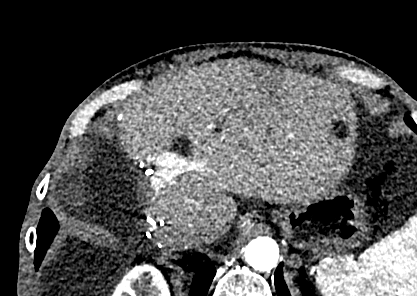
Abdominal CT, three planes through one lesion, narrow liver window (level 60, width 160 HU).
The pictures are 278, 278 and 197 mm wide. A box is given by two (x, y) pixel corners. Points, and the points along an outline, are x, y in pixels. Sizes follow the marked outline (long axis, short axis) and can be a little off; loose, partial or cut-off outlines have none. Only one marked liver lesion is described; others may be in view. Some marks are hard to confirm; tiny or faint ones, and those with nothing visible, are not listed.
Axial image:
There is a hypoattenuating focal lesion in the liver, measuring about 14 x 11 mm. Its attenuation is about 0 HU; the adjacent liver is about 70 HU. Its margin is well defined. It lies within (331, 121)-(348, 139).
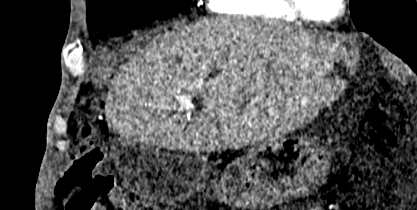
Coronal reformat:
14 x 12 mm. Its bounding box is (331, 60)-(348, 79).
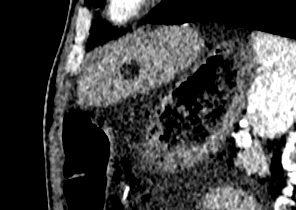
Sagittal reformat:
15 x 13 mm. Location on the image: (121, 60)-(139, 79).
Impression: The lesion spans 12 mm transverse, 13 mm anteroposterior and 13 mm craniocaudal, volume about 1.1 mL.